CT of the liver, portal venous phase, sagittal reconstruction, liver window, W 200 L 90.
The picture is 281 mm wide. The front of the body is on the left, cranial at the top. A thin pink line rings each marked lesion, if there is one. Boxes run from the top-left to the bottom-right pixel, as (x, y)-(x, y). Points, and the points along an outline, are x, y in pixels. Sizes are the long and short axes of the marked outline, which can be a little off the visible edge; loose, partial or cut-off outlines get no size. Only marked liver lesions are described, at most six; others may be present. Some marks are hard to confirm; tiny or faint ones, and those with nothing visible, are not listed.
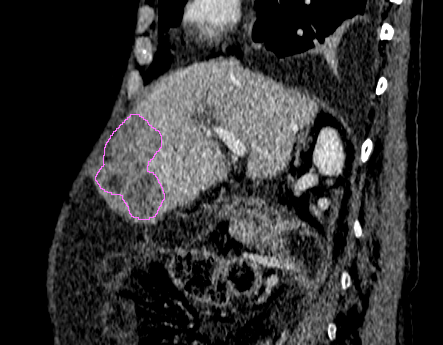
FINDINGS: A lobulated hypoattenuating lesion is seen mainly in the left lobe; it measures about 67 x 36 mm overall on this plane. It measures about 75 HU against about 105 HU in the liver around it. It could be a cluster of lesions or two adjacent lesions that have merged.
Conclusion: Lobulated hypoattenuating lesion mainly in the left lobe, up to 6.7 cm here.